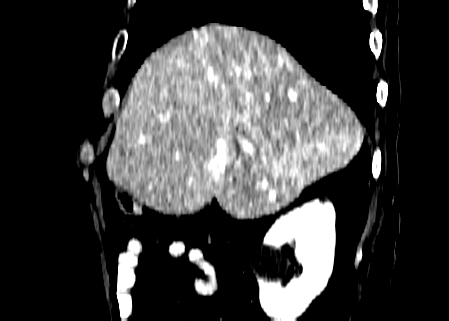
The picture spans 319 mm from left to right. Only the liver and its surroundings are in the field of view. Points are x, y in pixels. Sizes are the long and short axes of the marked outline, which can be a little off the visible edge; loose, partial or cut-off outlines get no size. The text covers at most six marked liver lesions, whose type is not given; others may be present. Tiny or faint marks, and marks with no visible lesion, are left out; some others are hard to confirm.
Abdominal CT, sagittal reformatted image, narrow liver window (level 100, width 150 HU).
Findings: Hyperattenuating lesion in the right lobe. It measures about 145 HU against about 125 HU in the liver around it. Location on the image: (201, 37).
IMPRESSION: Hyperattenuating lesion in the right lobe on this plane.